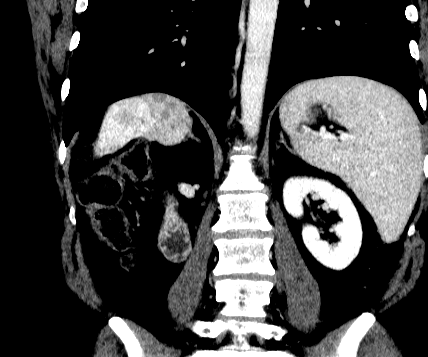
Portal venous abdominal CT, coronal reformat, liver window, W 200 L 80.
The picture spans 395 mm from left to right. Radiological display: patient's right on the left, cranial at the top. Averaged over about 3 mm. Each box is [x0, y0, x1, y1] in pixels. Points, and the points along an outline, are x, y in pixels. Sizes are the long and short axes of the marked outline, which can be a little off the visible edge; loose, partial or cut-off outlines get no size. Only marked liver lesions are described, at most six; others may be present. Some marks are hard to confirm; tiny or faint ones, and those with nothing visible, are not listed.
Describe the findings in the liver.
A hypoattenuating lesion is seen in the right liver lobe, abutting the liver capsule.
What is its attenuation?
Its attenuation is about 95 HU; the adjacent liver is about 120 HU.
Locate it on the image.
Location on the image: (169, 106).